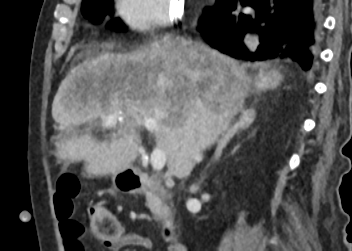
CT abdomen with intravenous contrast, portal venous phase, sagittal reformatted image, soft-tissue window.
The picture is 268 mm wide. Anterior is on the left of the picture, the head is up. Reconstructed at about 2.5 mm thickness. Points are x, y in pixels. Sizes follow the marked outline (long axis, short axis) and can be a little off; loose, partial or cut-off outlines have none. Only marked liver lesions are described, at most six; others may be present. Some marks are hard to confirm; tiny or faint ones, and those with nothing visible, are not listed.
One marked liver lesion appears as two separate parts on this plane. (1a) Hypoattenuating part, 14.5 x 6.7 cm overall, in the liver, at (162, 81). (1b) Hypoattenuating part in the liver, at (273, 79). Part 1a's attenuation is about 65 HU; the adjacent liver is about 110 HU. It enhances only in part, measuring from about 35 to 100 HU. It could be a cluster of lesions or two adjacent lesions that have merged.